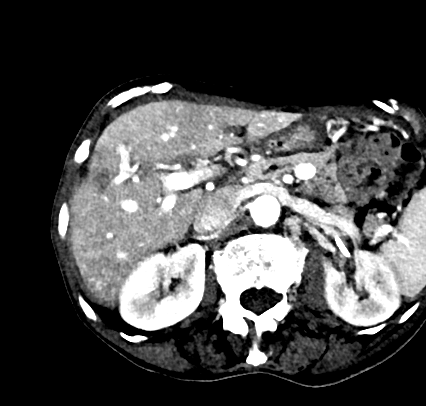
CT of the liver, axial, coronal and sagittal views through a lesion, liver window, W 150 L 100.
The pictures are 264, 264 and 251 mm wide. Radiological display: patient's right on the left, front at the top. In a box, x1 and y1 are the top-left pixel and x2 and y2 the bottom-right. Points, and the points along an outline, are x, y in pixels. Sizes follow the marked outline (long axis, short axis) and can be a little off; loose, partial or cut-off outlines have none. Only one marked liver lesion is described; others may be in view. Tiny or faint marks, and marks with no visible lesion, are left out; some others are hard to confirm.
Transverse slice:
This slice shows a hypoattenuating lesion in the liver, about 14 by 12 mm. Its attenuation is about 85 HU; the adjacent liver is about 120 HU. Its bounding box is x1=93 y1=169 x2=111 y2=191.
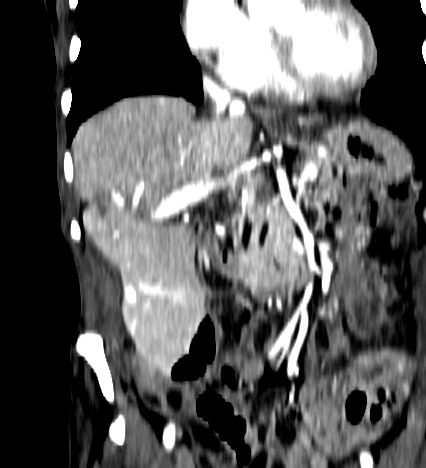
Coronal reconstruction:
Position: (102, 201).
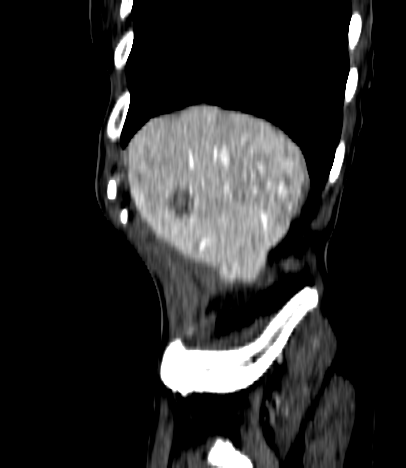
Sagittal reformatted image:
18 by 15 mm. It lies within x1=168 y1=190 x2=191 y2=217.
Summary: Hypoattenuating lesion in the liver.